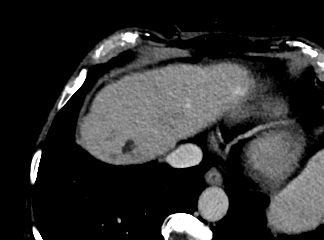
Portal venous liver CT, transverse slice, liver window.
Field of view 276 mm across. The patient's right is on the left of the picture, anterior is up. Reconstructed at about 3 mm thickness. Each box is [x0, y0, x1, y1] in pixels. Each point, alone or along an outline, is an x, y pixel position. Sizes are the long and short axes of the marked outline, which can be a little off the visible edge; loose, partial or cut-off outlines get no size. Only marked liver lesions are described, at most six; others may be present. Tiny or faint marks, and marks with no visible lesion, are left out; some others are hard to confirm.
Description: Two marked liver lesions are seen on this slice. (1) Ovoid hypoattenuating lesion, 13 x 10 mm, in the liver, outline 127,140 132,140 135,146 130,152 124,153 122,151 122,147. (2) 8 mm hyperattenuating lesion in the liver, outline 234,88 241,88 242,89 241,93 239,95 236,95 234,93. Lesion 1 is hypoattenuating to the liver parenchyma by about 65 HU (25 versus 90 HU). Its margin is well defined.
Summary: Multiple liver lesions, up to 1.3 cm here.